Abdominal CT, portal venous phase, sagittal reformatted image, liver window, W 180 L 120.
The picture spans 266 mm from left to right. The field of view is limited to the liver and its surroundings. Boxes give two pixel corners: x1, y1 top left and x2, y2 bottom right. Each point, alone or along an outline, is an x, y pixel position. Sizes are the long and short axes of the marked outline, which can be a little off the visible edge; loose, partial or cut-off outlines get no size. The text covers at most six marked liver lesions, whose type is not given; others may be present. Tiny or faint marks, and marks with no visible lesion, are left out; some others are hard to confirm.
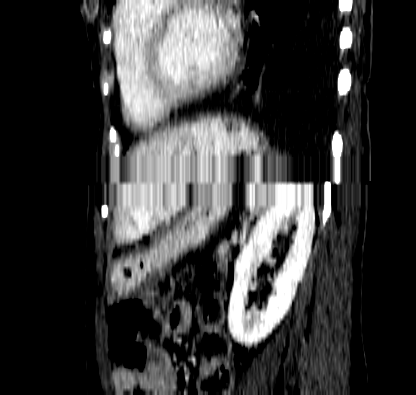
Description: Two marked liver lesions are seen on this plane. (1) Hypoattenuating focal lesion in the liver, at (228, 124). (2) Hypoattenuating lesion, in the liver, at (236, 129).
Summary: Multiple liver lesions.